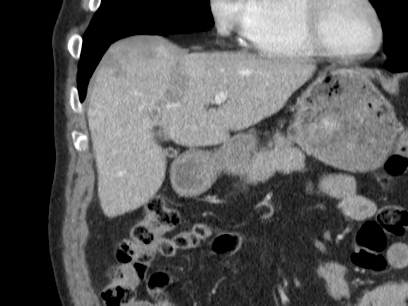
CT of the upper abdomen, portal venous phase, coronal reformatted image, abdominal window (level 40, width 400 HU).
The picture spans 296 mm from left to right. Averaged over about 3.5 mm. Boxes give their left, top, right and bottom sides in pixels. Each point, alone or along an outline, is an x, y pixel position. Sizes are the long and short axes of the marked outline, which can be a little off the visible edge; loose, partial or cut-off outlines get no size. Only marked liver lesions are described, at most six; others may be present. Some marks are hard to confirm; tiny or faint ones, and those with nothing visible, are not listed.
Findings: One marked liver lesion appears as two separate parts on this plane. (1a) Ovoid hypoattenuating part, 3.0 x 1.6 cm, in the liver, within left=165, top=61, right=189, bottom=101. (1b) Hypoattenuating part, in the right liver lobe, subcapsular, at (145, 47). Part 1a's attenuation is about 75 HU; the adjacent liver is about 105 HU.